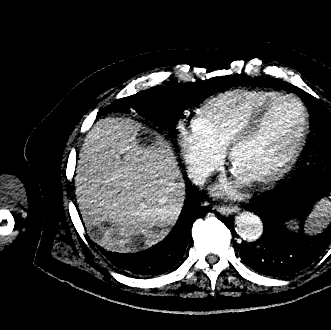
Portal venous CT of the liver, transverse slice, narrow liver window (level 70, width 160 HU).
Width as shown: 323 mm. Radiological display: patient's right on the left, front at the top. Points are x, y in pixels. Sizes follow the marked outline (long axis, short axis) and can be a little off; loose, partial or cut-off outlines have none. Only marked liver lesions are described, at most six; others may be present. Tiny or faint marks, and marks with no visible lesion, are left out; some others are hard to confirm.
There are at least four marked areas on this slice; they are parts of at least two liver lesions. (1a) Hypoattenuating, poorly enhancing part, in the right hepatic lobe, toward the back, at (98, 232). It is larger on the slices below. (1b) Poorly enhancing, hypoattenuating part in the right liver lobe, posteriorly, subcapsular, at (136, 243). This slice passes near its upper end. (2) Rounded hypoattenuating focal lesion, in the liver, at (146, 138). This slice passes near its lower end. (1c) Hypoattenuating part, in the right hepatic lobe, toward the back, at (157, 229). It is larger on the slices below. Part 1a is hypoattenuating to the liver parenchyma by about 35 HU (45 versus 80 HU). It may consist of adjoining lesions.